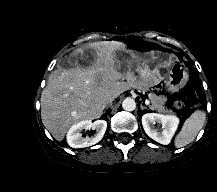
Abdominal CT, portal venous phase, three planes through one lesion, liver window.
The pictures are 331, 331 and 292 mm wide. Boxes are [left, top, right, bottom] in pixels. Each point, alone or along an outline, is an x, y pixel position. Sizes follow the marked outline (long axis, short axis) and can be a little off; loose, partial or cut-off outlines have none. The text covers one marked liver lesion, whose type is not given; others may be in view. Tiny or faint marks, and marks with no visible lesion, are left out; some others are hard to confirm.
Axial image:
A round hypoattenuating lesion is seen in the left lobe; it measures about 12 by 12 mm on this slice. It is hypoattenuating to the liver parenchyma by about 50 HU (40 versus 90 HU). Its bounding box is [160, 68, 167, 75].
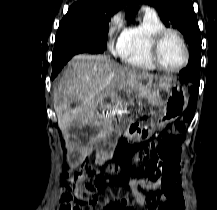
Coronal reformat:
13 by 11 mm. Position: [160, 91, 167, 97].
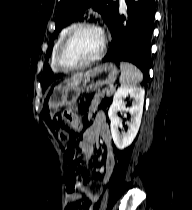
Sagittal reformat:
13 by 11 mm. It lies within [68, 91, 75, 97].
Summary: The lesion has a longest axial diameter of 12 mm over all slices, spans 12 mm from top to bottom and holds about 0.93 mL.